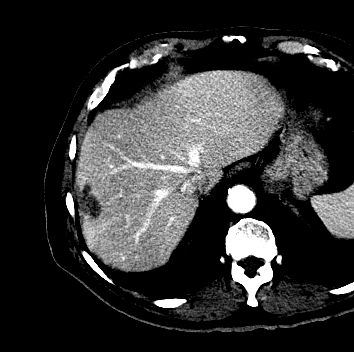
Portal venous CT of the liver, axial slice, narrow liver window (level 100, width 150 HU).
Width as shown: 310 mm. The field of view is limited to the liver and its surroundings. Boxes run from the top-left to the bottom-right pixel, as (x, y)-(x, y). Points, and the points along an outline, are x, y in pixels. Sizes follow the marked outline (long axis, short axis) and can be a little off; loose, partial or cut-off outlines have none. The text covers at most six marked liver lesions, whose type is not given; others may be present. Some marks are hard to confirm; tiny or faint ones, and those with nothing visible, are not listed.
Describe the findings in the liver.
This slice shows a hypoattenuating, poorly enhancing mass lesion in the right hepatic lobe. This slice passes near its upper end.
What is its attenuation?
It is hypoattenuating to the liver parenchyma by about 60 HU (55 versus 115 HU).
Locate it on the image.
Location on the image: (88, 204).